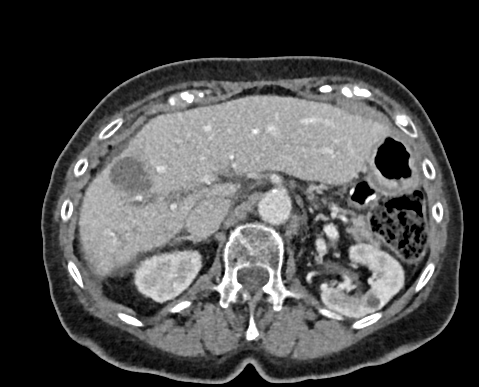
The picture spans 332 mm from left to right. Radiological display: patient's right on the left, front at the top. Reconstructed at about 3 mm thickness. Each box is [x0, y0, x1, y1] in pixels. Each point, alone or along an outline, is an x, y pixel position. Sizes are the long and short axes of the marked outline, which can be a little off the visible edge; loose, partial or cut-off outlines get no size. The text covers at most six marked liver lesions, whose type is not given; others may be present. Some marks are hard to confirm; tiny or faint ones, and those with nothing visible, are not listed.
CT abdomen with intravenous contrast, portal venous phase, axial slice, abdominal window (level 50, width 350 HU).
A hypoattenuating mass lesion is seen in the right hepatic lobe; it measures about 3.1 x 2.4 cm on this slice. It is hypoattenuating to the liver parenchyma by about 70 HU (35 versus 105 HU). Its margin is well defined. Location on the image: [110, 156, 151, 193].